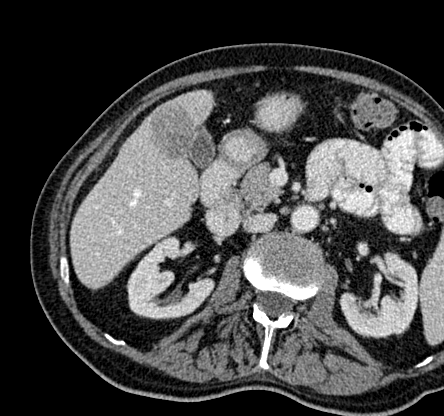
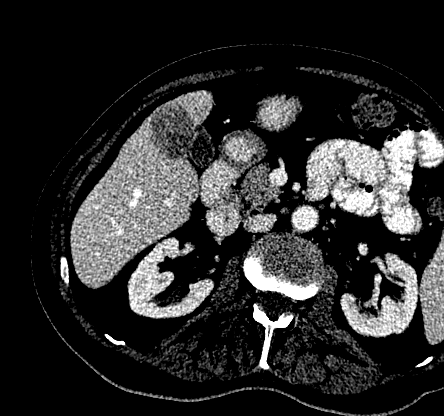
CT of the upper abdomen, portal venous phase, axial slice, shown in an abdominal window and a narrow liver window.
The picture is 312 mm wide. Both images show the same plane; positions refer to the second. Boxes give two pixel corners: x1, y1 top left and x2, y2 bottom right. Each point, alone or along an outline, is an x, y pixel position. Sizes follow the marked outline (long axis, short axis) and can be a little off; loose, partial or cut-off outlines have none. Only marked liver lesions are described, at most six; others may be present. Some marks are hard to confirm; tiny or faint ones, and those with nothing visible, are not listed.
Description: There is a hypoattenuating mass lesion in the liver, measuring about 39 by 30 mm. It is hypoattenuating to the liver parenchyma by about 45 HU (70 versus 115 HU). Its bounding box is x1=150 y1=104 x2=193 y2=158.
Impression: Hypoattenuating mass lesion, 3.9 cm, in the liver.